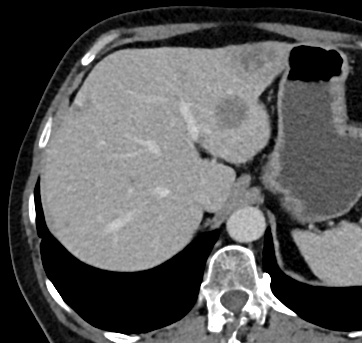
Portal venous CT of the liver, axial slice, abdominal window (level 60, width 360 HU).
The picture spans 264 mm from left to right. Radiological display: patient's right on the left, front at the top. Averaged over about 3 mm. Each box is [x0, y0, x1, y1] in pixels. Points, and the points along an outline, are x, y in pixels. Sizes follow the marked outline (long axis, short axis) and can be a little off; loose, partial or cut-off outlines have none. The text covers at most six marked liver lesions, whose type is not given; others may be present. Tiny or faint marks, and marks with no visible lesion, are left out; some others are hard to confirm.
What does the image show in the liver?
Three focal liver lesions are marked on this slice. (1) Oval hypoattenuating lesion, 36 by 26 mm, in the left liver lobe, subcapsular, outline 254,44 270,44 274,47 277,53 276,61 271,67 271,73 267,78 263,78 255,74 238,73 230,63 230,54 232,49. (2) 27 by 23 mm poorly enhancing, hypoattenuating focal lesion in the left hepatic lobe, outline 234,96 239,97 246,103 248,107 247,116 236,128 221,128 217,123 215,116 215,107 222,99. (3) Hypoattenuating lesion, in the right lobe, anteriorly, at (86, 104).
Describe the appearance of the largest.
Lesion 1's attenuation is about 65 HU; the adjacent liver is about 100 HU.